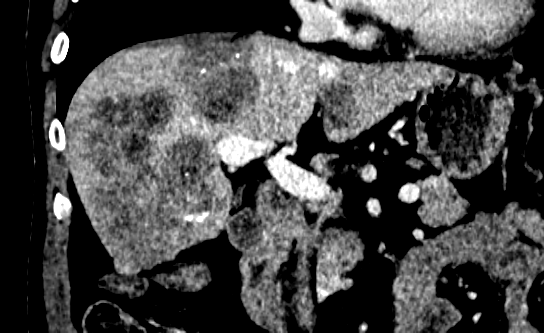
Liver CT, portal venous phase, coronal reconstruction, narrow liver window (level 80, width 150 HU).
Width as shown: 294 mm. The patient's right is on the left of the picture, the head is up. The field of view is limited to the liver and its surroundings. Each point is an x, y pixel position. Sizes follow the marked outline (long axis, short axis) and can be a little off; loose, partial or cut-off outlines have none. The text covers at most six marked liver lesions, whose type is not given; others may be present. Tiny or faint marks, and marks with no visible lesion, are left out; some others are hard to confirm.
Description: This plane shows three marked liver lesions. (1) Large hypoattenuating mass lesion, in the right lobe, abutting the liver capsule, at (146, 210). (2) Hypoattenuating lesion, 53 x 42 mm, in the liver, abutting the liver capsule, at (216, 67). (3) Poorly enhancing, hypoattenuating lesion, 28 x 23 mm, in the liver, subcapsular, at (340, 110). Lesion 1's attenuation is about 65 HU; the adjacent liver is about 95 HU. It is partially enhancing, ranging from about 35 to 100 HU.
Conclusion: Multiple liver lesions. All are hypoattenuating to the liver.